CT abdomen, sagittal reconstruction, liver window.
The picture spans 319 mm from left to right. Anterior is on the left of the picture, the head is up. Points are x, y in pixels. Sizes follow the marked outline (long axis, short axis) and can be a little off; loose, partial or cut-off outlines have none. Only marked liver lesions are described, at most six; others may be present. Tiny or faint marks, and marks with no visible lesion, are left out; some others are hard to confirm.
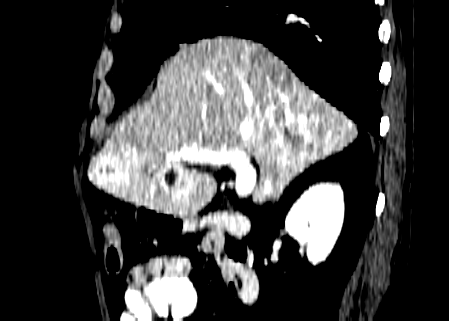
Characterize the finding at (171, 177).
Hypoattenuating focal lesion in the liver. This plane passes near its edge. It is hypoattenuating to the liver parenchyma by about 95 HU (40 versus 135 HU). Its margin is well defined.
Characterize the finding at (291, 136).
Hypoattenuating lesion in the right liver lobe. It is hypoattenuating to the liver parenchyma by about 25 HU (120 versus 145 HU). Its attenuation is heterogeneous, from about 90 to 150 HU. Its outline is notched, as when neighboring lesions touch.